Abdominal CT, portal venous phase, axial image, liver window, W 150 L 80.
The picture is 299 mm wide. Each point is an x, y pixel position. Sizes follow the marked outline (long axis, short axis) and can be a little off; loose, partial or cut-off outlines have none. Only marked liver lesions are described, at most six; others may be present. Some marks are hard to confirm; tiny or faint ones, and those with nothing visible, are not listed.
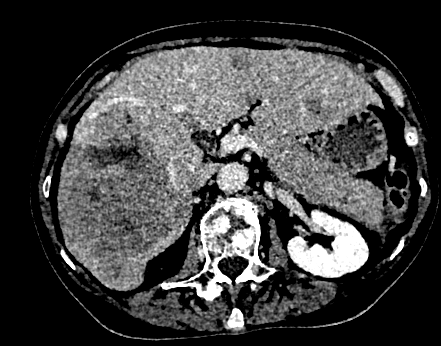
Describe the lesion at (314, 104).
Ovoid hypoattenuating focal lesion in the left liver lobe. This slice passes near its upper end. Its attenuation is about 65 HU; the adjacent liver is about 90 HU.
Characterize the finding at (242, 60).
Round faintly hypoattenuating lesion in the left liver lobe, about 14 x 13 mm. It measures about 75 HU against about 90 HU in the liver around it.
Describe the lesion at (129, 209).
Large hypoattenuating lesion mostly in the right hepatic lobe. Its attenuation is about 65 HU; the adjacent liver is about 90 HU.